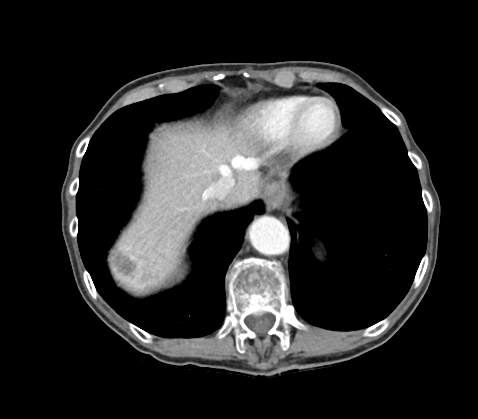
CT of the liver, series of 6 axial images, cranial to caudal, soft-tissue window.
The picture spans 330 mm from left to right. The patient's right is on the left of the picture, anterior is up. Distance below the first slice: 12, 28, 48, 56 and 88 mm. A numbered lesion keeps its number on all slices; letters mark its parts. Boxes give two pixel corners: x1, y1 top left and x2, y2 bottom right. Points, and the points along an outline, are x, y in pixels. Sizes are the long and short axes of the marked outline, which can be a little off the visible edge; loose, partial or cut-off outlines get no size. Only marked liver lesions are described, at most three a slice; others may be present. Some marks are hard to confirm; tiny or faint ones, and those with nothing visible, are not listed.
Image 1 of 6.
(1) This slice shows a hypoattenuating focal lesion in the right lobe, toward the back. This slice passes near its upper end. It is hypoattenuating to the liver parenchyma by about 60 HU (75 versus 135 HU). Location on the image: (125, 265).
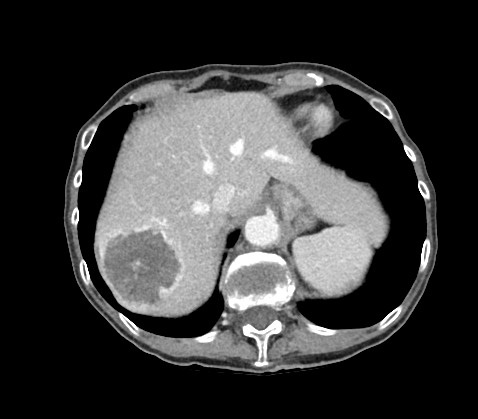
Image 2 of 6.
(1) There is a hypoattenuating lesion in the right lobe, posteriorly, abutting the liver capsule. It is hypoattenuating to the liver parenchyma by about 90 HU (55 versus 145 HU). Its margin is well defined. Position: (138, 265).
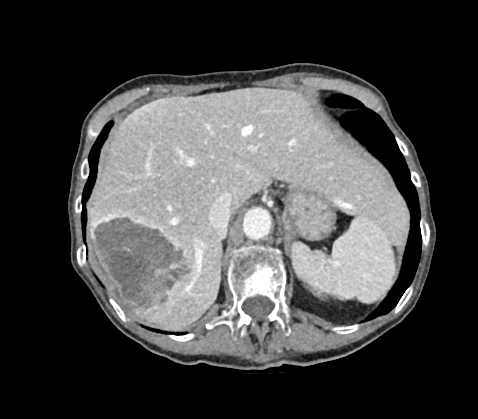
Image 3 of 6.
(1) Hypoattenuating mass lesion in the right hepatic lobe, about 71 by 55 mm. It is hypoattenuating to the liver parenchyma by about 90 HU (50 versus 140 HU). It is heterogeneous, ranging from about 25 to 100 HU. Location on the image: x1=95 y1=219 x2=188 y2=306.
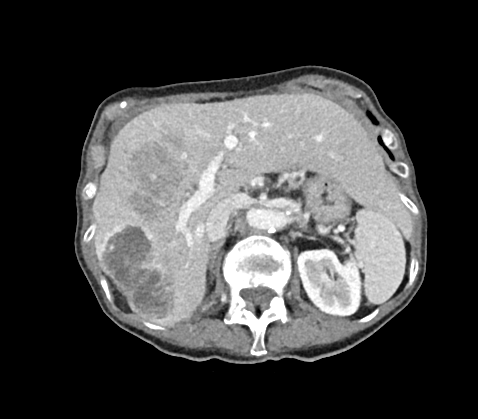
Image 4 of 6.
This slice shows two marked liver lesions. (1) Hypoattenuating mass lesion, 68 by 36 mm, in the right lobe, within x1=102 y1=226 x2=173 y2=317. (2) 62 by 39 mm hypoattenuating lesion mainly in the right lobe, within x1=129 y1=134 x2=185 y2=219. Lesion 1's attenuation is about 55 HU; the adjacent liver is about 140 HU. Its attenuation is heterogeneous, from about 30 to 110 HU.
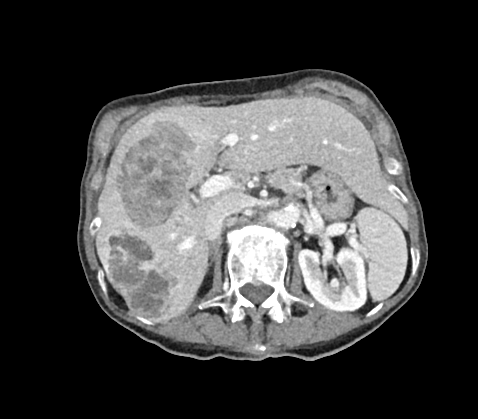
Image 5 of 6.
Two marked liver lesions are seen on this slice. (2) Oval hypoattenuating mass, 76 by 48 mm, mainly in the right lobe, within x1=118 y1=122 x2=194 y2=227. (1) Hypoattenuating lesion, 65 by 35 mm, in the right liver lobe, subcapsular, within x1=107 y1=233 x2=175 y2=317. Lesion 2 measures about 95 HU against about 145 HU in the liver around it. Its attenuation is heterogeneous, from about 50 to 120 HU.
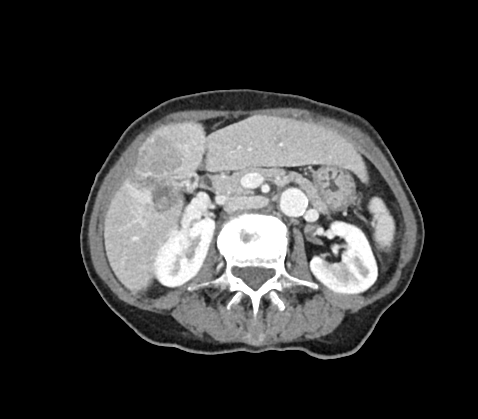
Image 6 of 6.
(2) There is a hypoattenuating mass mostly in the right hepatic lobe. Its attenuation is about 110 HU; the adjacent liver is about 145 HU. It is heterogeneous, ranging from about 60 to 140 HU. Position: (162, 160).
IMPRESSION: Two marked liver lesions are seen on these slices in the right lobe.